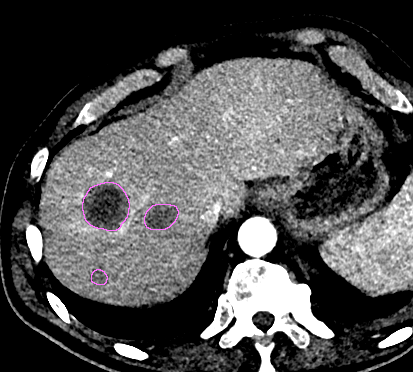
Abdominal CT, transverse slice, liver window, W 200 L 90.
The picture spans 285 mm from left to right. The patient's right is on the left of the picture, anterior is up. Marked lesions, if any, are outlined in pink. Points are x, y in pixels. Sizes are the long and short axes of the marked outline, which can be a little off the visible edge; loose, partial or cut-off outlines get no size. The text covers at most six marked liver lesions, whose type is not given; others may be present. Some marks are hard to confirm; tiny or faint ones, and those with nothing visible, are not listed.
Findings: Three focal liver lesions are marked on this slice. (1) 33 by 32 mm rounded hypoattenuating lesion in the right hepatic lobe, at (106, 206). (2) Hypoattenuating focal lesion, 24 by 17 mm, in the right hepatic lobe, at (160, 216). (3) Hypoattenuating lesion, 10 by 10 mm, in the right liver lobe, toward the back, at (99, 277). Lesion 1 measures about 40 HU against about 115 HU in the liver around it.
Conclusion: Three liver lesions in the right lobe, the largest 3.3 cm on this slice. All are hypoattenuating to the liver.